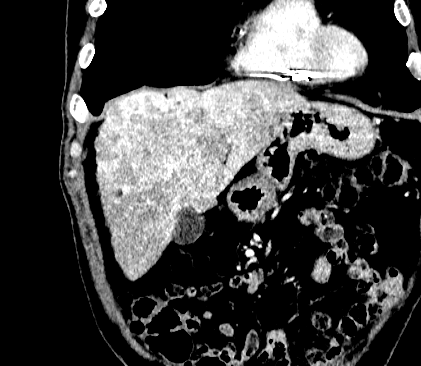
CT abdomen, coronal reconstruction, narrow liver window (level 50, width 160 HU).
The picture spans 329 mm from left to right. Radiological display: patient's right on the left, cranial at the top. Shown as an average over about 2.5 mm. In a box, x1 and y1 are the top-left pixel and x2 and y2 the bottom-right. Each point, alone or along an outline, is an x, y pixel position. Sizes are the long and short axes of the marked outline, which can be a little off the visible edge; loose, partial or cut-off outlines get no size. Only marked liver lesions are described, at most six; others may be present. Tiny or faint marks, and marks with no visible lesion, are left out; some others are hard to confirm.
Description: This plane shows at least five marked areas, which belong to at least four liver lesions. (1a) Large part in the liver, at (157, 137). (2) Focal lesion, in the right liver lobe, subcapsular, at (107, 141). (3) 16 by 15 mm focal lesion in the left hepatic lobe, within x1=244 y1=93 x2=262 y2=112. (1b) Mildly hypoattenuating part in the liver, at (156, 189). (4) Focal lesion, in the right liver lobe, at (115, 110). Part 1a's outline is notched, as when neighboring lesions touch.
IMPRESSION: Multiple liver lesions in both lobes.